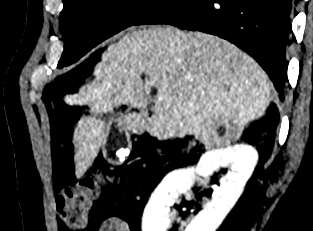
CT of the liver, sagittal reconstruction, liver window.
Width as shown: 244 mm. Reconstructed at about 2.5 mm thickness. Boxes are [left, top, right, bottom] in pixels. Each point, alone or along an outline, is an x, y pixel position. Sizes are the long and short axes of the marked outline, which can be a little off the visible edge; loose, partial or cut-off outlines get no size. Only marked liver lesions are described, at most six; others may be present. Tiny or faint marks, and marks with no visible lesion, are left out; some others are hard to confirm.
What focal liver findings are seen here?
A hypoattenuating focal lesion is seen in the right hepatic lobe, posteriorly.
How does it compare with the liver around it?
Its attenuation is about 85 HU; the adjacent liver is about 115 HU. Its attenuation is heterogeneous, from about 30 to 115 HU.
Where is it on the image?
Location on the image: (225, 128).